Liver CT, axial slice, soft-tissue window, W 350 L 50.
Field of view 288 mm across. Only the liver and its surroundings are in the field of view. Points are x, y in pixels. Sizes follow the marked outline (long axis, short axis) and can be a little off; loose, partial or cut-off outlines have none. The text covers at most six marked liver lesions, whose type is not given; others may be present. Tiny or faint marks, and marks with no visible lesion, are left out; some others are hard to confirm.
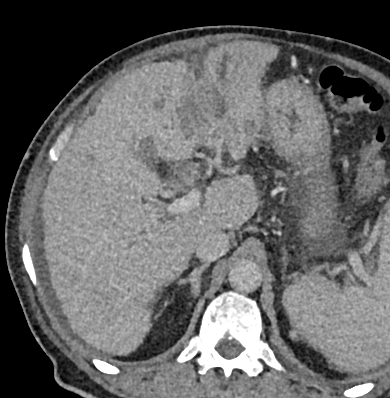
Four focal liver lesions are marked on this slice. (1) Large lobulated hypoattenuating lesion in the left liver lobe, at (205, 109). (2) Hypoattenuating lesion in the liver, at (148, 144). (3) 9 mm hypoattenuating lesion in the left hepatic lobe, at (159, 104). (4) Hypoattenuating lesion in the left hepatic lobe, at (251, 124). Lesion 1's attenuation is about 60 HU; the adjacent liver is about 80 HU. Its attenuation is heterogeneous, from about 25 to 85 HU. Its outline is notched, as when neighboring lesions touch.